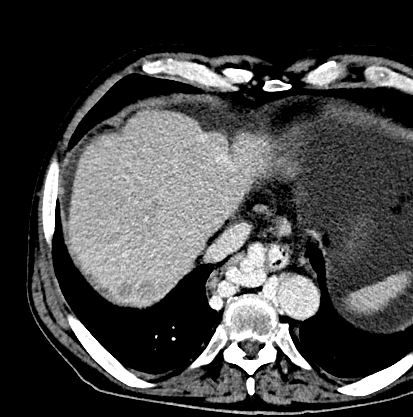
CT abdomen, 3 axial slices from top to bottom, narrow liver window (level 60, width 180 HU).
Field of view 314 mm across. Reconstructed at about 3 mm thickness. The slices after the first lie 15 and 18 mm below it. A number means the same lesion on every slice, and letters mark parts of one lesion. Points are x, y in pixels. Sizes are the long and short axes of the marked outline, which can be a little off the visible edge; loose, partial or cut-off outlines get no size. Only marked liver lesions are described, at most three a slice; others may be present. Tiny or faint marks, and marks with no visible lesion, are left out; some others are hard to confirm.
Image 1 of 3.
(1) There is a rounded hypoattenuating focal lesion in the right hepatic lobe, posteriorly, measuring about 11 x 10 mm. It measures about 70 HU against about 95 HU in the liver around it. Location on the image: (124, 290).
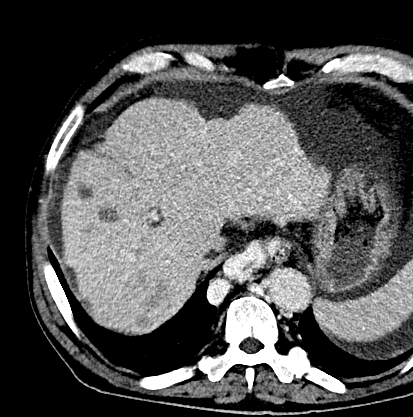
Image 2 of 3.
This slice shows three marked liver lesions. (2) Hypoattenuating lesion in the right lobe, posteriorly, at (160, 293). (3) 16 x 12 mm oval hypoattenuating lesion in the right lobe, at (107, 214). (4) Rounded hypoattenuating lesion, 14 x 12 mm, in the right liver lobe, at (84, 191). Lesion 2 is hypoattenuating to the liver parenchyma by about 20 HU (75 versus 95 HU).
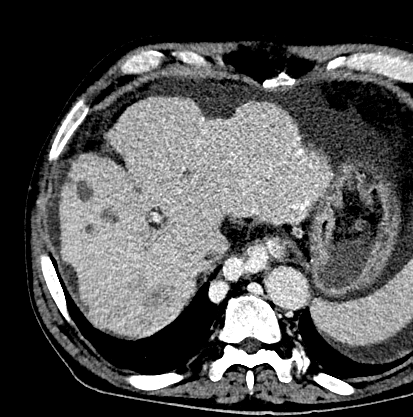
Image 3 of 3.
Four marked liver lesions are seen on this slice. (2) Slightly hypoattenuating focal lesion in the right liver lobe, posteriorly, at (160, 294). (4) 16 x 13 mm hypoattenuating focal lesion in the right hepatic lobe, at (84, 191). (3) 15 x 11 mm ovoid hypoattenuating lesion in the right liver lobe, at (108, 215). Lesion 2 measures about 75 HU against about 90 HU in the liver around it.
Summary: These slices show five marked liver lesions in the right lobe.